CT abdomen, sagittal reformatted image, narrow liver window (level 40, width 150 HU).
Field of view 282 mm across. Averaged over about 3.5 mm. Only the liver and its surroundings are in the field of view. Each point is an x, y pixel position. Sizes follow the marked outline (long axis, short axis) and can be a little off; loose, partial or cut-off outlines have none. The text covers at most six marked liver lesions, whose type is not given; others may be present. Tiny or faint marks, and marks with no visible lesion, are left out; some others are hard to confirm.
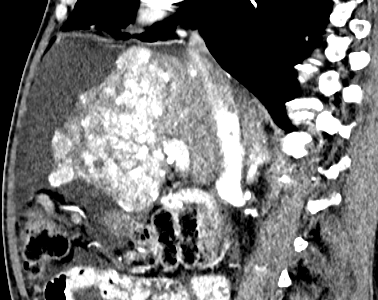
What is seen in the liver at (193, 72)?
Hyperattenuating lesion in the liver. Only its margin lies in this plane.
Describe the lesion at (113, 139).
Large lobulated hyperattenuating mass mainly in the left lobe. It is hyperattenuating to the liver parenchyma by about 60 HU (85 versus 25 HU). Its attenuation is heterogeneous. It could be a cluster of lesions or two adjacent lesions that have merged.